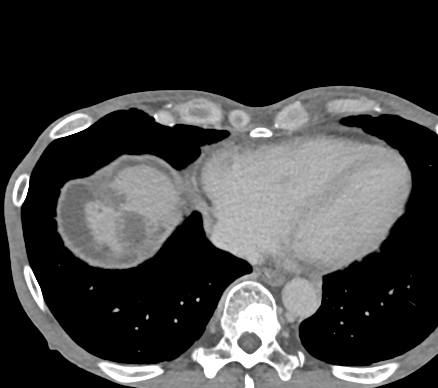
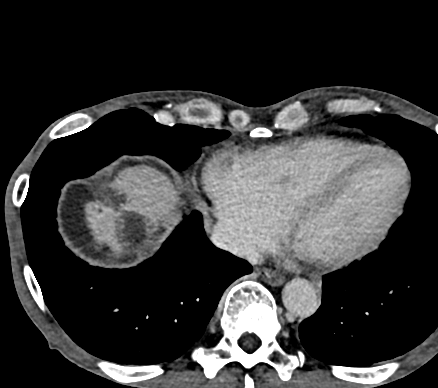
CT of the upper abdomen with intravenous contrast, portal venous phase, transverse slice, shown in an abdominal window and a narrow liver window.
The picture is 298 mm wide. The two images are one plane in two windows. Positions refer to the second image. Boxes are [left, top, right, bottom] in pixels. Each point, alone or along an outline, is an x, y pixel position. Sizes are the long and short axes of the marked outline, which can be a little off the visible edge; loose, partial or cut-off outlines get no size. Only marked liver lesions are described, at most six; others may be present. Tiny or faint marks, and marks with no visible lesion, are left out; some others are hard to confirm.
FINDINGS: A hypoattenuating, poorly enhancing mass is seen in the right liver lobe. It measures about 40 HU against about 95 HU in the liver around it. It could be a cluster of lesions or two adjacent lesions that have merged. Position: (133, 232).
Conclusion: Hypoattenuating, poorly enhancing mass in the right liver lobe on this slice.